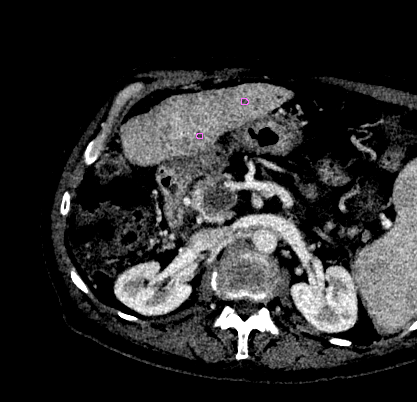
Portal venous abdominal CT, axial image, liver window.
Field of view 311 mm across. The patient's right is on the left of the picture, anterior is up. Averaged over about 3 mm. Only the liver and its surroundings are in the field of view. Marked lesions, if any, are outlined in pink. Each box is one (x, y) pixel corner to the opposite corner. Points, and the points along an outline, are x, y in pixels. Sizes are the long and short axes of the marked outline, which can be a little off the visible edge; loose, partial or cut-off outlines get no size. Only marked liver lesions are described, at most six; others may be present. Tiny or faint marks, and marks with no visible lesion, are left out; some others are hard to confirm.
Two marked liver lesions are seen on this slice. (1) Hypoattenuating focal lesion, 5 mm, in the left lobe, at (244, 101). (2) 4 mm hypoattenuating lesion in the liver, at (199, 135). At this size, both are too small to characterize.